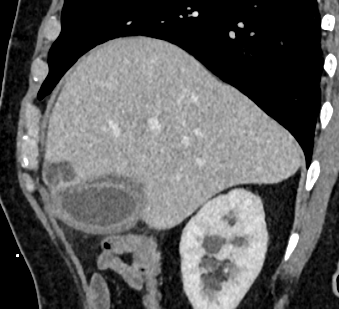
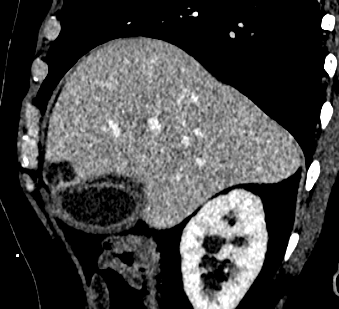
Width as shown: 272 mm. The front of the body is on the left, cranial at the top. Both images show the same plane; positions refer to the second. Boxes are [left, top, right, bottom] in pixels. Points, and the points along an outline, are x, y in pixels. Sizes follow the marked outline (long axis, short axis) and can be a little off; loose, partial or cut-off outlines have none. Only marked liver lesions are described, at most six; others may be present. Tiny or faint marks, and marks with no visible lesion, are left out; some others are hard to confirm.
CT of the upper abdomen, portal venous phase, sagittal reformatted image, shown in an abdominal window and a narrow liver window.
On this image: There is a hypoattenuating lesion in the liver, subcapsular, measuring about 26 by 20 mm. Its attenuation is about 20 HU; the adjacent liver is about 95 HU. Its edge follows 61,161 70,161 71,167 73,168 73,178 70,178 68,181 60,181 59,185 49,185 46,182 46,178 43,173 43,168 46,163 56,163.
Impression: Hypoattenuating lesion in the liver, 2.6 cm on this plane.